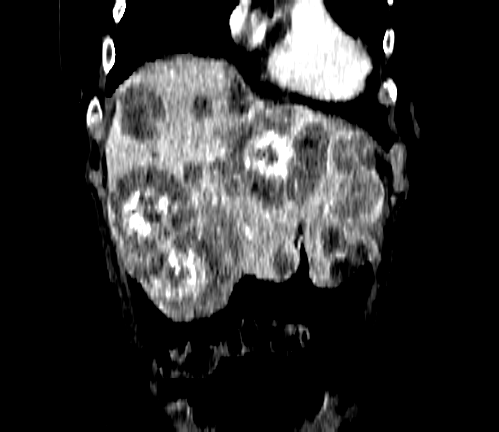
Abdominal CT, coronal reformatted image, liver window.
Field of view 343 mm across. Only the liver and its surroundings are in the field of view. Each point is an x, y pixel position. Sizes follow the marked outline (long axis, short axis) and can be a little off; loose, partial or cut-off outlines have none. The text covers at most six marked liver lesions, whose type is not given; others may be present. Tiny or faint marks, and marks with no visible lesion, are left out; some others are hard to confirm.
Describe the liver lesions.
One marked liver lesion appears as six separate parts on this plane. (1a) Large heterogeneous part, in the left lobe, at (267, 155). (1b) Large heterogeneous part, in the liver, at (152, 212). (1c) Hypoattenuating part, 44 x 31 mm, in the liver, at (141, 107). (1d) Lobulated hypoattenuating part, in the left lobe, subcapsular, at (347, 259). (1e) Hypoattenuating part, 24 x 16 mm, in the left lobe, abutting the liver capsule, at (284, 262). (1f) Round hypoattenuating part, 17 x 14 mm, in the left lobe, at (202, 105).
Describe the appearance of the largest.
Part 1a's attenuation is heterogeneous, from about 65 to 190 HU. It could be a cluster of lesions or two adjacent lesions that have merged.